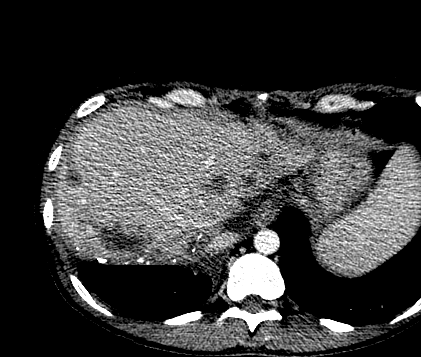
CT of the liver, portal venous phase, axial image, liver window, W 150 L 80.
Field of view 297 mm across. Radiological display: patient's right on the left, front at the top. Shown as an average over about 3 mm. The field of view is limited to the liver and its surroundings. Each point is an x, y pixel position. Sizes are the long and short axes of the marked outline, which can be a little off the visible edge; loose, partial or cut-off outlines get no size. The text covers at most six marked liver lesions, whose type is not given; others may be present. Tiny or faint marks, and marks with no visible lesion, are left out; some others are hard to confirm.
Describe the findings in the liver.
Four focal liver lesions are marked on this slice. (1) 34 by 20 mm hypoattenuating, poorly enhancing mass lesion in the liver, at (130, 240). (2) Ovoid hypoattenuating, poorly enhancing lesion, 17 by 13 mm, in the liver, at (217, 184). (3) Poorly enhancing, hypoattenuating focal lesion, 12 by 10 mm, in the liver, at (73, 177). (4) Hypoattenuating focal lesion in the liver, at (263, 156).
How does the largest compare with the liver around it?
Lesion 1 measures about 45 HU against about 85 HU in the liver around it.